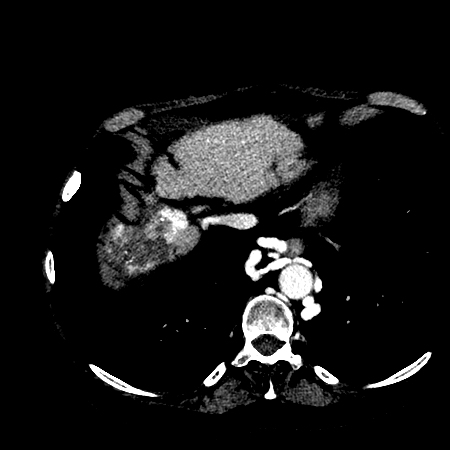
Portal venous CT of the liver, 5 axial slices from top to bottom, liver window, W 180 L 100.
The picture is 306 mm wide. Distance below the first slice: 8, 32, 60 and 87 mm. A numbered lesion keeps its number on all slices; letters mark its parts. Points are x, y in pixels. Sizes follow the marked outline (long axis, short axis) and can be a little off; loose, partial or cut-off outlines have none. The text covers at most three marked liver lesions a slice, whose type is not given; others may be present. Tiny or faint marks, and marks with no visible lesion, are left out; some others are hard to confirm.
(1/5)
(1) A hypoattenuating mass lesion is seen in the right lobe. It measures about 65 HU against about 120 HU in the liver around it. It shows heterogeneous contrast enhancement, from about 40 to 105 HU. Location on the image: (143, 246).
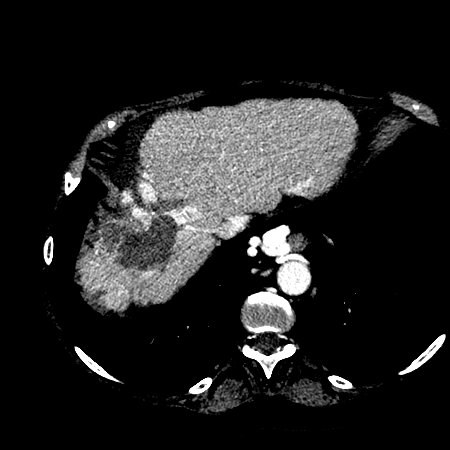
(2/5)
(1) There is a hypoattenuating, poorly enhancing mass in the right hepatic lobe. It is hypoattenuating to the liver parenchyma by about 55 HU (60 versus 115 HU). Location on the image: (147, 247).
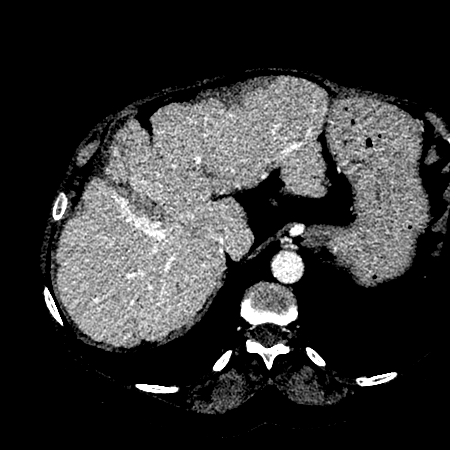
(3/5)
(2) There is a hypoattenuating focal lesion in the left hepatic lobe, abutting the liver capsule. Its attenuation is about 75 HU; the adjacent liver is about 115 HU. Location on the image: (263, 82).
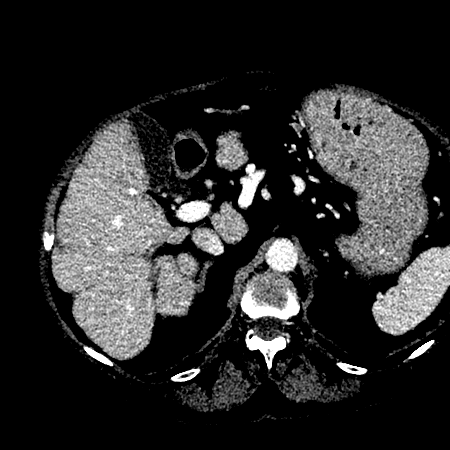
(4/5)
No marked lesion here. The liver measures about 125 HU.
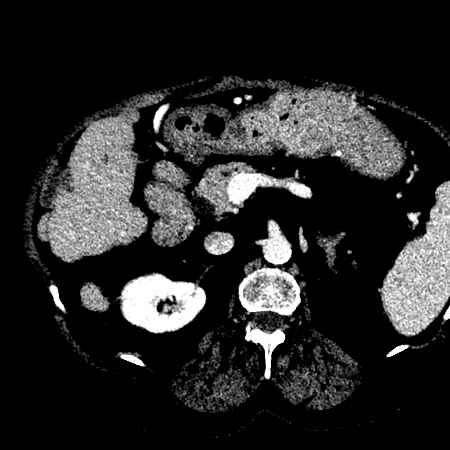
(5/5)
(3) There is a hypoattenuating lesion in the right lobe, toward the front, measuring about 0.3 cm. At this size it is too small to characterize. Location on the image: (105, 158).
Summary: The scan holds three marked liver lesions in both lobes.